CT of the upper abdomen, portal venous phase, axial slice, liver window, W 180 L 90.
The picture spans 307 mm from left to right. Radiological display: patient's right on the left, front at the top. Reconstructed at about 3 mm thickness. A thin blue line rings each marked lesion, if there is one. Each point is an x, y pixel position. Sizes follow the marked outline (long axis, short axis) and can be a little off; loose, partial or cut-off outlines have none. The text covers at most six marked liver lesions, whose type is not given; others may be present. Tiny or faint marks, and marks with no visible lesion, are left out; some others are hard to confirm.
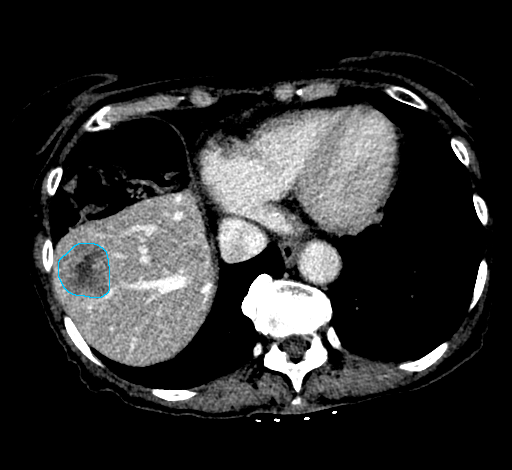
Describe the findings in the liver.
There is a rounded hypoattenuating lesion in the right lobe, measuring about 34 x 32 mm.
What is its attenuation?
It is hypoattenuating to the liver parenchyma by about 35 HU (75 versus 110 HU). It enhances unevenly, from about 40 to 105 HU.